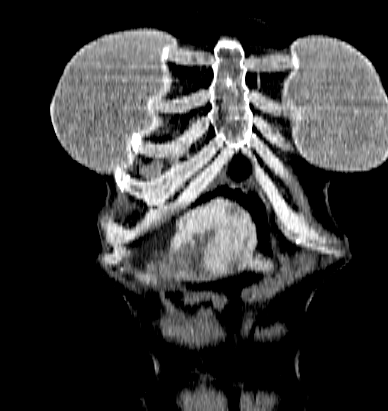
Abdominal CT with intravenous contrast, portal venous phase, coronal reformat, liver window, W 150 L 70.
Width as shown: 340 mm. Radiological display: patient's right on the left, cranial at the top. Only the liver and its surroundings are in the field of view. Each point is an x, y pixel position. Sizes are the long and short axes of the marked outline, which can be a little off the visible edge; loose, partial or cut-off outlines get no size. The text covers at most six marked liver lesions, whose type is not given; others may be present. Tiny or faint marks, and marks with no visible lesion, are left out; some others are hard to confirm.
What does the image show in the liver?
This plane shows at least three marked liver lesions. (1) Hypoattenuating, poorly enhancing mass lesion in the left hepatic lobe, at (199, 242). (2) Hypoattenuating focal lesion, mainly in the left lobe, at (195, 268). (3) Hypoattenuating lesion, in the left hepatic lobe, at (233, 210). This plane passes near its edge.
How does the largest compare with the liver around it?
Lesion 1 is hypoattenuating to the liver parenchyma by about 45 HU (55 versus 100 HU). It may consist of adjoining lesions.